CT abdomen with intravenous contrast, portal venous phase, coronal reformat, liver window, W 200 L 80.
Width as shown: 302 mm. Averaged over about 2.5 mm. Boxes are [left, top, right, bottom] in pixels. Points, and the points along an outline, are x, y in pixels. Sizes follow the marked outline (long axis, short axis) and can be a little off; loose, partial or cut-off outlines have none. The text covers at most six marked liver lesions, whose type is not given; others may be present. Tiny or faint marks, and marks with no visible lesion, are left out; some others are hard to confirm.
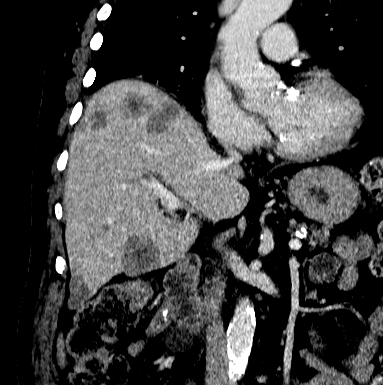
{"findings": "There are at least four marked areas on this plane; they are parts of at least three liver lesions. (1a) Hypoattenuating part, 48 by 31 mm overall, mostly in the right hepatic lobe, outline 130,93 144,94 151,100 154,100 161,95 169,96 170,98 177,101 181,106 181,111 178,116 172,120 165,130 159,133 150,133 147,130 146,119 144,117 125,116 121,111 123,99 126,95. (2) Rounded hypoattenuating, poorly enhancing mass, in the right hepatic lobe, subcapsular, at (141, 254). Only its margin lies in this plane. (1b) 21 by 17 mm rounded hypoattenuating, poorly enhancing part in the right liver lobe, outline 97,105 102,106 107,110 109,118 108,122 104,127 98,128 97,130 93,130 86,123 89,113. (3) Poorly enhancing, hypoattenuating lesion, in the right liver lobe, at (80, 291). This plane passes near its edge.", "appearance": "Part 1a is hypoattenuating to the liver parenchyma by about 35 HU (65 versus 100 HU). It may consist of adjoining lesions.", "impression": "Multiple liver lesions in the right lobe, up to 4.8 cm here. All are hypoattenuating to the liver."}